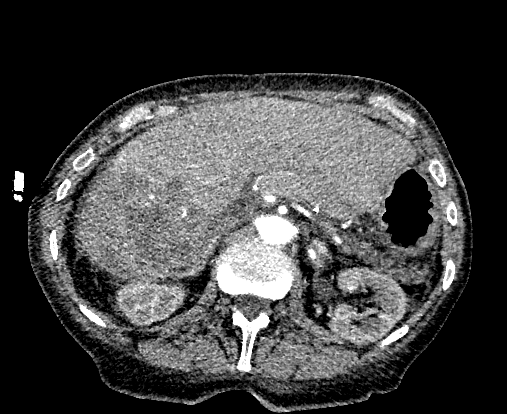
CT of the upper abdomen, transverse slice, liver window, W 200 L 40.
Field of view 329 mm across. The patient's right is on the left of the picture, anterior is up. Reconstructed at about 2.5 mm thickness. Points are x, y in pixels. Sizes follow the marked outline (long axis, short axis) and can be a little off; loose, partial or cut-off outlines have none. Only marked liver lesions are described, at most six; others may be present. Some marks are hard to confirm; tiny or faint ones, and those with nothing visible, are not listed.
On this image: There is a large mass lesion mainly in the right lobe. It could be a cluster of lesions or two adjacent lesions that have merged. Location on the image: (165, 246).
Impression: Large mass lesion mainly in the right lobe.